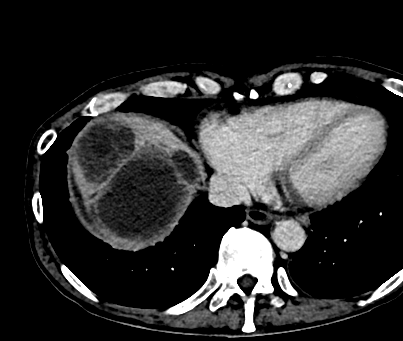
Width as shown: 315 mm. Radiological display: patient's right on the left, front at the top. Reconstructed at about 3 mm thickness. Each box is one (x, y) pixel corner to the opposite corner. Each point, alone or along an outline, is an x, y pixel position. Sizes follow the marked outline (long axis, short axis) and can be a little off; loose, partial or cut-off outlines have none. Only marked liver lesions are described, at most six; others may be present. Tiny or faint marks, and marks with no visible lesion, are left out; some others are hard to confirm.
Portal venous CT of the liver, transverse slice, liver window, W 150 L 80.
- Findings: Hypoattenuating mass mainly in the right lobe, about 103 x 93 mm.
- Appearance: It measures about 25 HU against about 75 HU in the liver around it.
- Position: Its outline runs through 106,118 114,119 131,129 138,151 148,146 157,147 168,154 185,151 199,168 198,180 186,187 187,195 181,211 169,228 153,240 135,242 112,233 93,220 92,208 108,183 88,180 74,151 80,134 89,125.
- Impression: Hypoattenuating mass mainly in the right lobe, 10.3 cm on this slice.